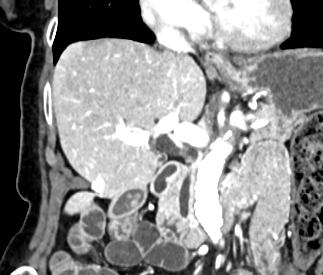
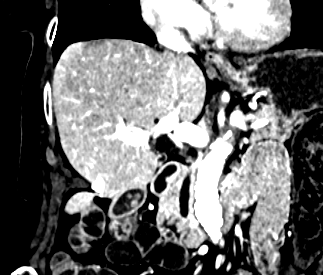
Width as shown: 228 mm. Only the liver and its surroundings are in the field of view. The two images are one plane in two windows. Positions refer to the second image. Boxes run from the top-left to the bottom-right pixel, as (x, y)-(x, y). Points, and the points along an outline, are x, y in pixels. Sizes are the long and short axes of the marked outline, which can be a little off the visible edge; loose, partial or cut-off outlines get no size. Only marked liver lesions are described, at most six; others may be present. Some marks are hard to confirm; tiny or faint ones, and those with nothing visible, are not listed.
Portal venous CT of the liver, coronal reformatted image, shown in an abdominal window and a narrow liver window.
This plane shows a markedly hyperattenuating lesion in the right hepatic lobe, about 9 mm. It contains markedly hyperattenuating material (over 300 HU) at (98, 185). Its edge follows (95, 180) (102, 180) (103, 189) (95, 190) (92, 188) (92, 183).